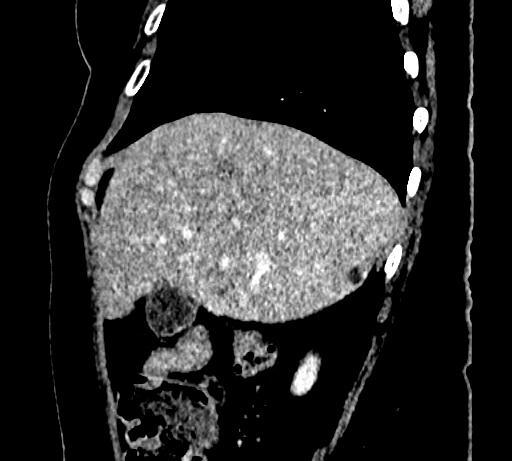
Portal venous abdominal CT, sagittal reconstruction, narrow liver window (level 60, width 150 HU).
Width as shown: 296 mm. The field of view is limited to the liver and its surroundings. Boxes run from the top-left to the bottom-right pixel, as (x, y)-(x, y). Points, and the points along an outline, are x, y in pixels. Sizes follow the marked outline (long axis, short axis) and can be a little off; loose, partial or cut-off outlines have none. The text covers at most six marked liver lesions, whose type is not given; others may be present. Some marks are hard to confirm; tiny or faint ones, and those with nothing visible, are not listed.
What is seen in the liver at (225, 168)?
Hypoattenuating focal lesion in the right liver lobe. It is hypoattenuating to the liver parenchyma by about 20 HU (55 versus 75 HU).
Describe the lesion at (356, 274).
Round hypoattenuating lesion in the right lobe, subcapsular, about 11 x 9 mm. It is hypoattenuating to the liver parenchyma by about 65 HU (10 versus 75 HU). Its margin is well defined.